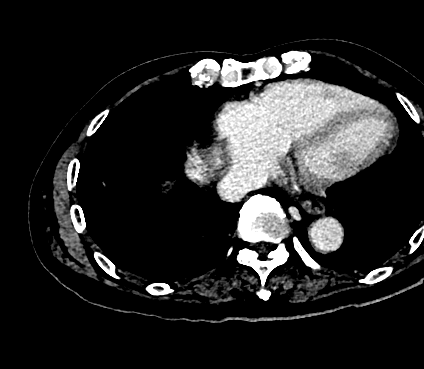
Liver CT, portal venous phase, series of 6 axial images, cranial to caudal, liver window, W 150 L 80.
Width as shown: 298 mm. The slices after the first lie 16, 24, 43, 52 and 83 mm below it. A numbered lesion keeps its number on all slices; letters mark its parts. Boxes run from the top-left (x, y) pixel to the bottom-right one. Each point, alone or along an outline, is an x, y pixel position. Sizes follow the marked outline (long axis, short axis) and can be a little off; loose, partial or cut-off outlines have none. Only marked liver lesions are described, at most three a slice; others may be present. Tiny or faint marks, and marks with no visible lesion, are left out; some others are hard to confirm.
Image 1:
(1) A lesion is seen in the liver, abutting the liver capsule. It is larger on the slices below. It shows heterogeneous contrast enhancement, from about 45 to 130 HU. Position: (212, 160).
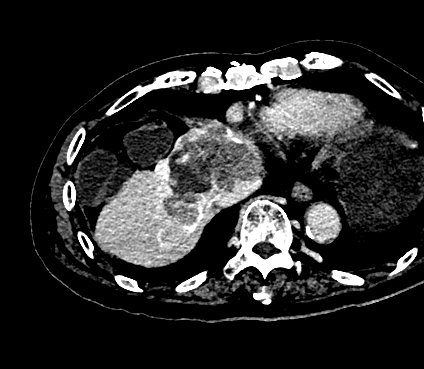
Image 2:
(1) This slice shows a large lobulated hypoattenuating mass mainly in the right lobe. It measures about 65 HU against about 110 HU in the liver around it. It is partially enhancing, ranging from about 25 to 135 HU. It lies at (210, 157).
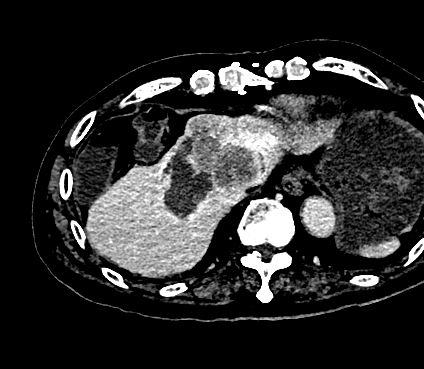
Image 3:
(1) There is a large hypoattenuating lesion in the liver. It is hypoattenuating to the liver parenchyma by about 50 HU (65 versus 115 HU). It is partially enhancing, ranging from about 25 to 130 HU. Position: (206, 158).
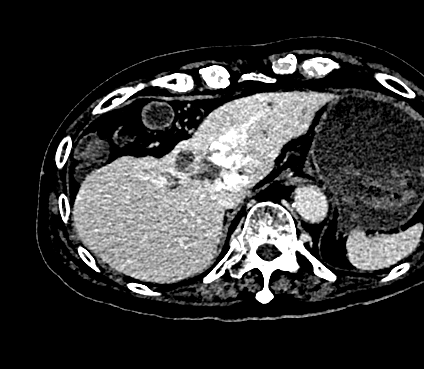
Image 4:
(1) A large heterogeneous mass lesion is seen in the liver. Position: (227, 164).
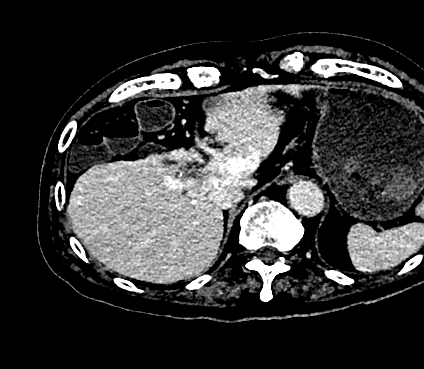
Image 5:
(1) Hyperattenuating mass lesion in the liver. It is larger on the slices above. It measures about 145 HU against about 115 HU in the liver around it. It is heterogeneous. Position: (235, 171).
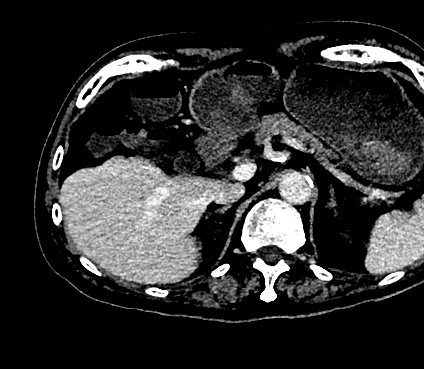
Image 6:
No focal liver lesion is marked on this slice. The liver measures about 105 HU.
Summary: One marked liver lesion is seen on these slices.